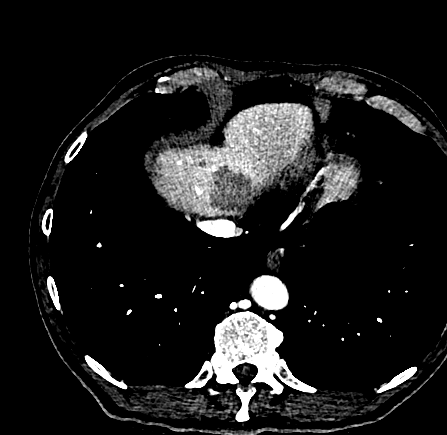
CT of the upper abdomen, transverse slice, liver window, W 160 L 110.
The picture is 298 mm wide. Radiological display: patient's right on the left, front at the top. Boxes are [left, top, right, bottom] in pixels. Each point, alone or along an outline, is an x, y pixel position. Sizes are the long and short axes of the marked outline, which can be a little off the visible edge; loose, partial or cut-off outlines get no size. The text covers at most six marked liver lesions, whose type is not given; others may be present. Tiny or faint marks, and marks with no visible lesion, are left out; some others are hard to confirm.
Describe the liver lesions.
There is a round hypoattenuating lesion mainly in the left lobe, measuring about 32 x 31 mm.
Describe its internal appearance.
It is hypoattenuating to the liver parenchyma by about 55 HU (95 versus 150 HU). It is well defined.
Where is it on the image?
Its edge follows 221,166 228,166 235,170 241,171 251,180 252,193 250,199 238,211 221,211 212,207 210,204 209,191 213,174.